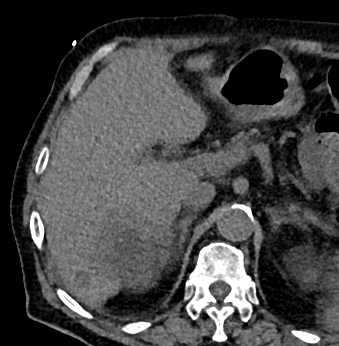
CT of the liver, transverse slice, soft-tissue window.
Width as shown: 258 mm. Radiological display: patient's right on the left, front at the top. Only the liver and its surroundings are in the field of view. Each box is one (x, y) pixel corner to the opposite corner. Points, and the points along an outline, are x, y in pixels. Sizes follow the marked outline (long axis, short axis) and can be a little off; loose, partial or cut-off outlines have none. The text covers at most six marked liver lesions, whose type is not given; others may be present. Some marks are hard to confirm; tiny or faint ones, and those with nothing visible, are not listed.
This slice shows two marked areas that join into one lesion outside it. (1a) Part in the right lobe, toward the back, at (123, 250). (1b) Rounded part, 1.2 x 1.0 cm, in the right liver lobe, toward the back, outline 80,271 86,272 89,275 90,279 88,284 81,285 77,281 76,274.